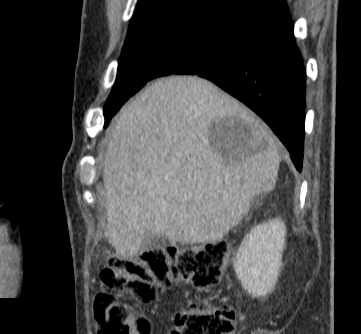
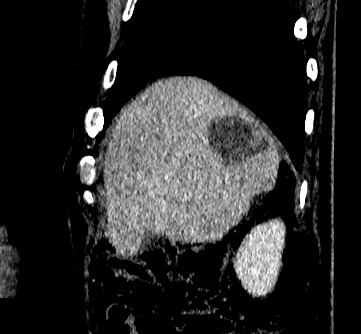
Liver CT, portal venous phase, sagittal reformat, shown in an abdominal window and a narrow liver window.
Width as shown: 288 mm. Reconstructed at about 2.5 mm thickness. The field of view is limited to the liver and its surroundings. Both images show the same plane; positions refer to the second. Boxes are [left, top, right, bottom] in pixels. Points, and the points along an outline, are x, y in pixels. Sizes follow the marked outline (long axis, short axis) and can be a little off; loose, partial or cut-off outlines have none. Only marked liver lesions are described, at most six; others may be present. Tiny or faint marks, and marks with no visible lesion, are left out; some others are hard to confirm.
A poorly enhancing, hypoattenuating mass lesion is seen in the right lobe, toward the back; it measures about 50 x 40 mm on this plane. It measures about 35 HU against about 80 HU in the liver around it. Outline: 234,114 237,114 248,122 254,124 260,135 267,142 267,147 263,152 257,153 241,163 225,165 222,158 213,150 209,143 208,127 213,119 223,117 224,115.